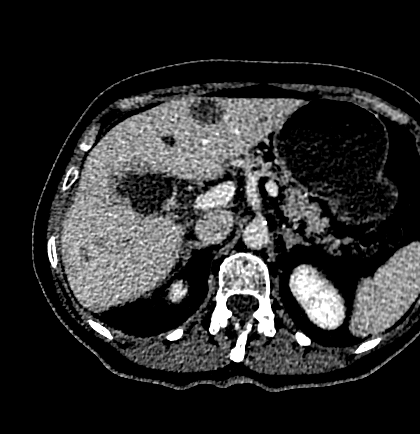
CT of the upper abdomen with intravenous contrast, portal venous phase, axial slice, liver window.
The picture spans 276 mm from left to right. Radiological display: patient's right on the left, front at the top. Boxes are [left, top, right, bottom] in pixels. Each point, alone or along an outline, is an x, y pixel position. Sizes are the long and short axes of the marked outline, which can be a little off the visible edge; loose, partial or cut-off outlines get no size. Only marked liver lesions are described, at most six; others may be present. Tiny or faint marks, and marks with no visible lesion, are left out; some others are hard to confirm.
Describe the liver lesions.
Hypoattenuating, poorly enhancing focal lesion mostly in the left hepatic lobe, about 22 by 18 mm.
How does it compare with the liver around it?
Its attenuation is about 40 HU; the adjacent liver is about 105 HU.
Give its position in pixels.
Outline: 201,97 214,98 221,104 223,113 218,122 208,124 199,123 193,118 190,113 190,107 195,100.